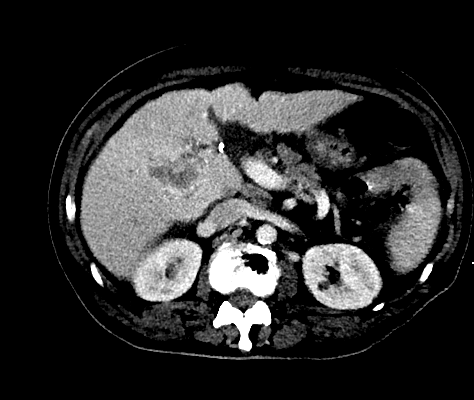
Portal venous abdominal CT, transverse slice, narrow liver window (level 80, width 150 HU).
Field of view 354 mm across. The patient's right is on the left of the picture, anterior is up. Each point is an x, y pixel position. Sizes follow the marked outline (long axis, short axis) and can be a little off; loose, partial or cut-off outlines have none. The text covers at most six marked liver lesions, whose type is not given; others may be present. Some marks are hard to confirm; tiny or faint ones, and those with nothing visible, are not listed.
This slice shows an ovoid hypoattenuating mass lesion in the liver, about 3.5 x 2.1 cm. It measures about 75 HU against about 105 HU in the liver around it.